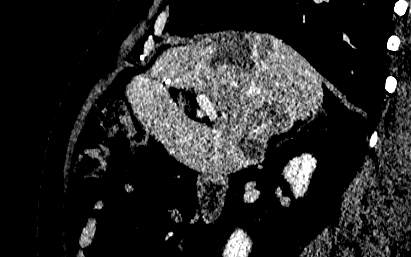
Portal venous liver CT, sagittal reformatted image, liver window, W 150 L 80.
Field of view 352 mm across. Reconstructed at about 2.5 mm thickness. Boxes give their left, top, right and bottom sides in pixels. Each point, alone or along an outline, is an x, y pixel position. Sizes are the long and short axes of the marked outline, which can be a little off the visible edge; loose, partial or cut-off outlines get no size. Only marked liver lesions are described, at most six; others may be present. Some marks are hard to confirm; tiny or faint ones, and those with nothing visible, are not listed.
Two focal liver lesions are marked on this plane. (1) 5.7 x 4.0 cm hypoattenuating lesion in the liver, subcapsular, within left=210, top=30, right=272, bottom=71. (2) Hypoattenuating mass, mainly in the right lobe, subcapsular, at (271, 118). Lesion 1's attenuation is about 50 HU; the adjacent liver is about 90 HU. It is partially enhancing, ranging from about 25 to 95 HU.